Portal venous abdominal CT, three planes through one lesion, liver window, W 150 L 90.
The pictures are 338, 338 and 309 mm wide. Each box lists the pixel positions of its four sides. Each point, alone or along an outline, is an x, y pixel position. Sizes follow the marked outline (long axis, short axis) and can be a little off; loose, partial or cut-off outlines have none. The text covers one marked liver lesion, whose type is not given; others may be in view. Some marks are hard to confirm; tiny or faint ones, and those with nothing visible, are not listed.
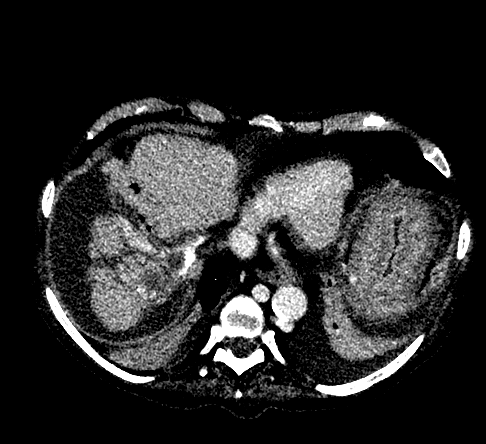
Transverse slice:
Faintly hypoattenuating mass in the right liver lobe. Its attenuation is about 80 HU; the adjacent liver is about 95 HU. It shows heterogeneous contrast enhancement, from about 45 to 120 HU. It lies at (150, 283).
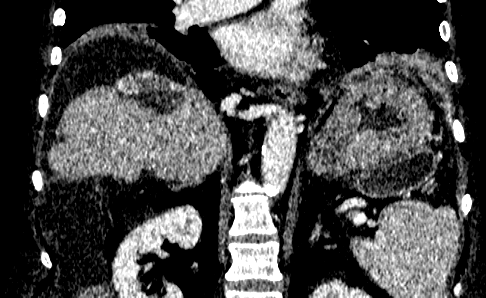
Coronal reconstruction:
49 x 27 mm. Its bounding box is left=117, top=72, right=184, bottom=114.
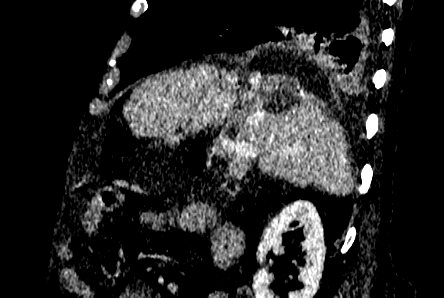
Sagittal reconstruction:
33 x 28 mm. Location on the image: left=261, top=75, right=306, bottom=113.
Conclusion: Faintly hypoattenuating mass in the right liver lobe.